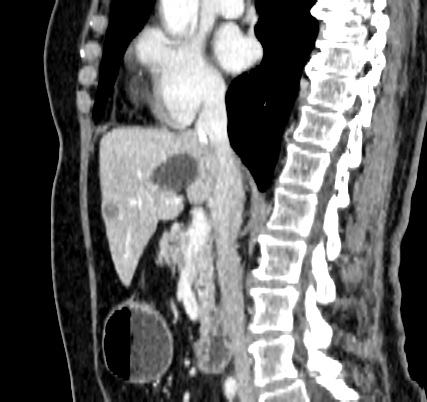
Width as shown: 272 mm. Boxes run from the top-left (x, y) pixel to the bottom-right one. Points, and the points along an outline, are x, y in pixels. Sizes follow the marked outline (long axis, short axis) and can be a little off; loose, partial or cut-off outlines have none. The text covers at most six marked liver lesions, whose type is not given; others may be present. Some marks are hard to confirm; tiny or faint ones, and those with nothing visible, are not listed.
CT abdomen, sagittal reformatted image, soft-tissue window.
Findings: Two focal liver lesions are marked on this plane. (1) 3.0 x 2.2 cm hypoattenuating lesion in the liver, within (153, 154) to (197, 191). (2) 1.3 x 1.0 cm hypoattenuating lesion in the left lobe, subcapsular, within (103, 204) to (118, 222). Lesion 1's attenuation is about 10 HU; the adjacent liver is about 135 HU. Its margin is well defined.
Conclusion: Two liver lesions, the largest 3.0 cm on this plane.